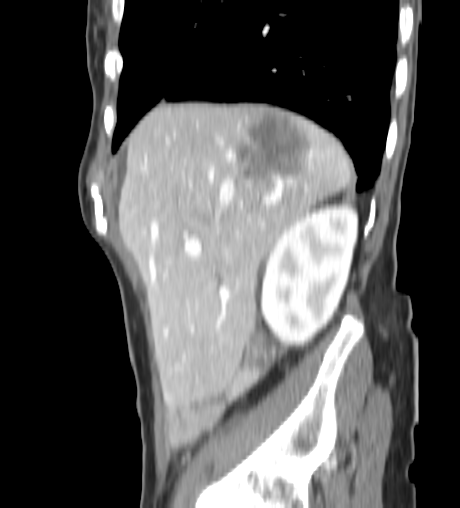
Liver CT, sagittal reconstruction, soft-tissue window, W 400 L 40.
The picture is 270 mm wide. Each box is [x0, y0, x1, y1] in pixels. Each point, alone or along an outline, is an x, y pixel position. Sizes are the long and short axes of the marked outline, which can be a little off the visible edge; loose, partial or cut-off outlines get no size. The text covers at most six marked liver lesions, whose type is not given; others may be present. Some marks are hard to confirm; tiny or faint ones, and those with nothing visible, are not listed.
{"findings": "There is a hypoattenuating lesion in the right hepatic lobe, measuring about 4.7 x 4.0 cm.", "appearance": "It measures about 55 HU against about 130 HU in the liver around it. It is heterogeneous, ranging from about 30 to 95 HU.", "position": "It lies within [237, 111, 309, 187].", "impression": "Hypoattenuating lesion in the right hepatic lobe, up to 4.7 cm here."}